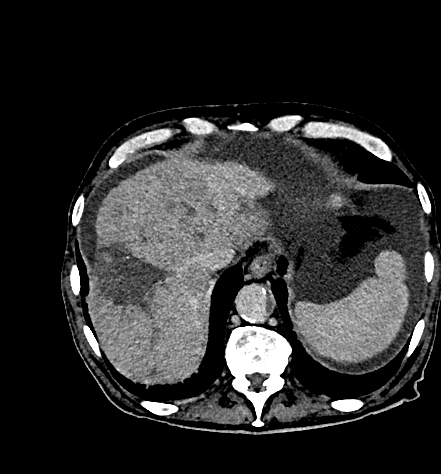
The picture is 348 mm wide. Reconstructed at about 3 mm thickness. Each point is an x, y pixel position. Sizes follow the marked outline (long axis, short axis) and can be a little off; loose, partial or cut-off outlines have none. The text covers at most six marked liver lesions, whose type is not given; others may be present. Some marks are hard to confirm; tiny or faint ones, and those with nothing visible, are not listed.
CT of the liver, axial image, liver window.
Description: A large heterogeneous mass is seen mainly in the right lobe. Its attenuation is heterogeneous, from about 20 to 75 HU. Location on the image: (151, 329).
Impression: Large heterogeneous mass mainly in the right lobe on this slice.